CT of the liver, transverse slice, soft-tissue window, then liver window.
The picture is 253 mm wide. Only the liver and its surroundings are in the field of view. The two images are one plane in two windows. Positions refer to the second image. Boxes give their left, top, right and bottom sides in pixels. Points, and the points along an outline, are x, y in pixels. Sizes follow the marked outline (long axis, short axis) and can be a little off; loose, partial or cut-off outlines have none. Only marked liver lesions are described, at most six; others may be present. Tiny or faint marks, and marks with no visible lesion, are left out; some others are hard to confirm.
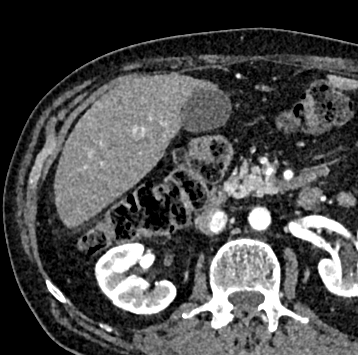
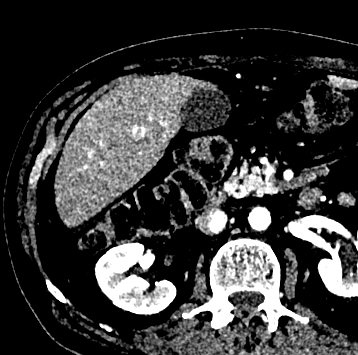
- Findings: Hyperattenuating lesion in the liver, about 0.9 cm. At this size it is too small to characterize.
- Position: left=134, top=126, right=144, bottom=136.
- Impression: Hyperattenuating lesion in the liver, up to 9 mm here.